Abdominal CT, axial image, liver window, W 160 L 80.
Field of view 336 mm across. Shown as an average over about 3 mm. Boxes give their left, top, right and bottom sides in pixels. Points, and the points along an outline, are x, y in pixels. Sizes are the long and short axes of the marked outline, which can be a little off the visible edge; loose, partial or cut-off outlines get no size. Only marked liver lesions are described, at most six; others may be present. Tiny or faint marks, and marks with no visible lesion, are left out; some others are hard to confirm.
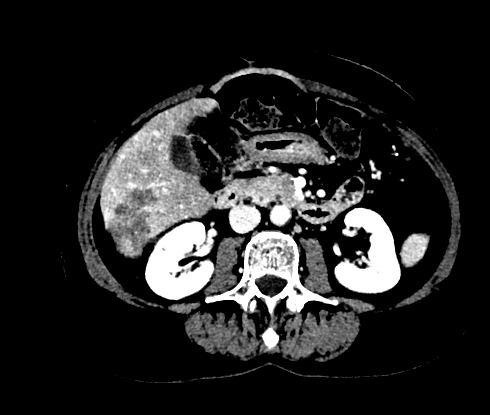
A hypoattenuating mass is seen in the right liver lobe, abutting the liver capsule; it measures about 4.5 x 3.0 cm on this slice. It measures about 80 HU against about 110 HU in the liver around it. It is heterogeneous, ranging from about 60 to 115 HU. Location on the image: left=108, top=189, right=156, bottom=251.